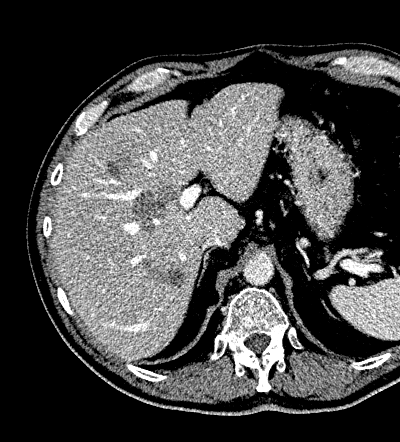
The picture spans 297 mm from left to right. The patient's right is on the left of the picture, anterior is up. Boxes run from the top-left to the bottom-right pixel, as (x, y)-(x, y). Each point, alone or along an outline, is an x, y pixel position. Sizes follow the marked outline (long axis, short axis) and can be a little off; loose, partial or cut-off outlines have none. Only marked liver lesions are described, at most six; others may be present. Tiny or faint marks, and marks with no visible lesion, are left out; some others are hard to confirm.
Liver CT, portal venous phase, axial image, narrow liver window (level 60, width 200 HU).
- Findings: Three focal liver lesions are marked on this slice. (1) 38 by 27 mm hypoattenuating, poorly enhancing lesion mostly in the right hepatic lobe, within (133, 184)-(176, 229). (2) Hypoattenuating, poorly enhancing mass lesion in the right hepatic lobe, at (171, 275). (3) Hypoattenuating lesion in the right liver lobe, at (121, 163). This slice passes near its lower end.
- Appearance: Lesion 1's attenuation is about 55 HU; the adjacent liver is about 85 HU.
- Impression: Multiple liver lesions in the right lobe. All are hypoattenuating to the liver.